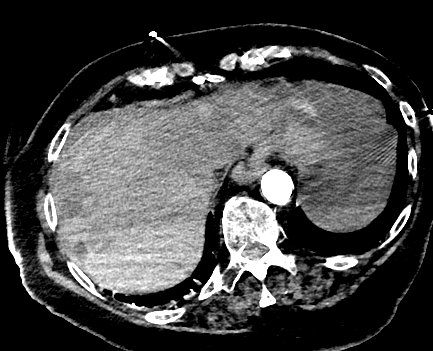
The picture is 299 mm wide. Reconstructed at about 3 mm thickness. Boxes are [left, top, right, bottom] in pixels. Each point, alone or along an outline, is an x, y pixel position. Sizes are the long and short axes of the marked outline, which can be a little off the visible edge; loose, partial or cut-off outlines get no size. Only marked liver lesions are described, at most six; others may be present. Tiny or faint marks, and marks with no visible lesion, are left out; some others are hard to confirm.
Liver CT, axial slice, narrow liver window (level 40, width 180 HU).
{"findings": "Two marked liver lesions are seen on this slice. (1) Slightly hypoattenuating mass, in the right hepatic lobe, at (67, 191). (2) Hypoattenuating lesion, in the right hepatic lobe, toward the back, at (80, 249).", "appearance": "Lesion 1's attenuation is about 50 HU; the adjacent liver is about 65 HU.", "impression": "Multiple liver lesions in the right lobe."}